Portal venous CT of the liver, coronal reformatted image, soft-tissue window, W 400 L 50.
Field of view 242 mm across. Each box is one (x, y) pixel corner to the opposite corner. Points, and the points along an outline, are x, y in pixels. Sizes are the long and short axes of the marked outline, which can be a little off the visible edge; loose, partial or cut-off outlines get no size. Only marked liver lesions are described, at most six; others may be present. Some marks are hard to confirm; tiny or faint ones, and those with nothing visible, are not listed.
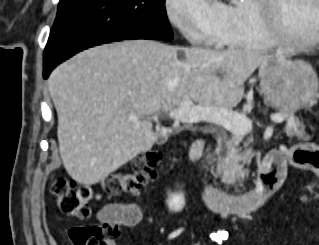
Description: There is a hypoattenuating focal lesion in the liver, measuring about 10 by 8 mm. It is hypoattenuating to the liver parenchyma by about 105 HU (5 versus 110 HU). It is well circumscribed. Outline: 177,49 182,49 184,51 185,58 183,60 178,60 176,56.
Impression: Hypoattenuating focal lesion in the liver, 1.0 cm on this plane.